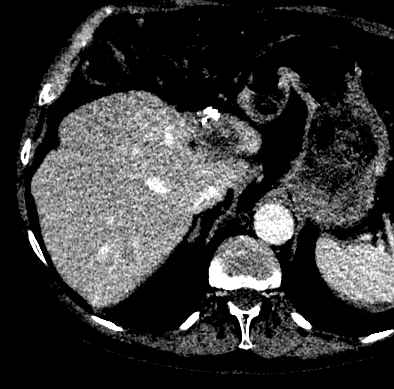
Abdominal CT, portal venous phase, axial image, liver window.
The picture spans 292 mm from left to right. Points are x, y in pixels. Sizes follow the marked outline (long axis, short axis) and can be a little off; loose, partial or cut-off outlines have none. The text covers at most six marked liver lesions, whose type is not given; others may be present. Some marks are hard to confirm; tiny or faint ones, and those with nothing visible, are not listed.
Description: Hypoattenuating lesion mainly in the left lobe, about 4.0 x 3.1 cm. Its attenuation is about 55 HU; the adjacent liver is about 105 HU. It is partially enhancing, ranging from about 20 to 85 HU.
Impression: Hypoattenuating lesion mainly in the left lobe, up to 4.0 cm here.